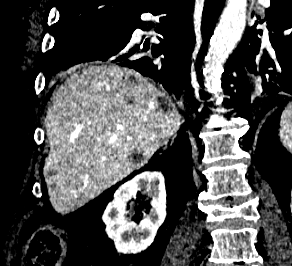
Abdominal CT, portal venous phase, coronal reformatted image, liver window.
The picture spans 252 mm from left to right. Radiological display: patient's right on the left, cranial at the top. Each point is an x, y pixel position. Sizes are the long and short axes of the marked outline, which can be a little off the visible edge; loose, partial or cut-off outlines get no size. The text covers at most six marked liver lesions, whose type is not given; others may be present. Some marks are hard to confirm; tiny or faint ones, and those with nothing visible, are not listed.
- Findings: Five marked liver lesions are seen on this plane. (1) Poorly enhancing, hypoattenuating focal lesion, 1.7 x 1.4 cm, in the right hepatic lobe, at (164, 104). (2) Rounded hypoattenuating, poorly enhancing focal lesion, 1.4 x 1.3 cm, in the right liver lobe, at (136, 156). (3) Hypoattenuating lesion, in the right lobe, at (132, 79). (4) 0.8 cm hypoattenuating lesion in the right hepatic lobe, at (130, 100). (5) 0.7 cm hypoattenuating lesion in the right lobe, at (51, 172).
- Appearance: Lesion 1 is hypoattenuating to the liver parenchyma by about 60 HU (50 versus 110 HU).
- Impression: Multiple liver lesions in the right lobe. All are hypoattenuating to the liver.